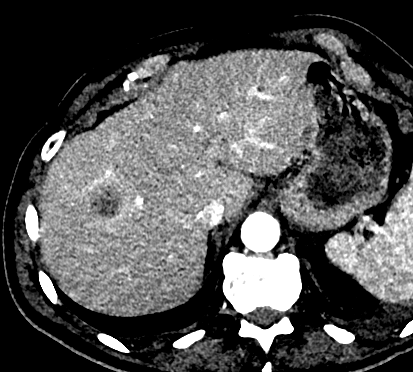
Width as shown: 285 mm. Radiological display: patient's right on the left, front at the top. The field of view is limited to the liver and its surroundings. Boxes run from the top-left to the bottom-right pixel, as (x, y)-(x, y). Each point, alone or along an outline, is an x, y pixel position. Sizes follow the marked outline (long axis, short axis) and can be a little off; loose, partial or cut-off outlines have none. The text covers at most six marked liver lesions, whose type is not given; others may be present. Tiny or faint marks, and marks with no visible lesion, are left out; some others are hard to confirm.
Abdominal CT, transverse slice, liver window, W 200 L 90.
There is a rounded hypoattenuating lesion in the right lobe. It is larger on the slices above. It measures about 60 HU against about 120 HU in the liver around it. Location on the image: (107, 204).